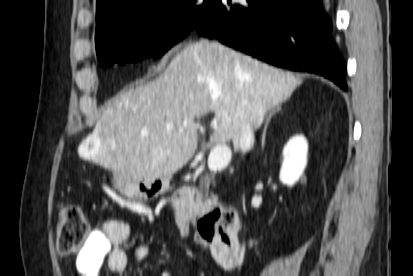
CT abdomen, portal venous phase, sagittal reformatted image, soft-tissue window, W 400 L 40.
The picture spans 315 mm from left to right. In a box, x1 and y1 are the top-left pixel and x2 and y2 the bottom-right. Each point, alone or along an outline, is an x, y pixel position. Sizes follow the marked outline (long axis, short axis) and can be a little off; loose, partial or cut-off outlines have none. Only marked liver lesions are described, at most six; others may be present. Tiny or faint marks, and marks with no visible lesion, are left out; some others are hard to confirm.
FINDINGS: This plane shows two marked liver lesions. (1) Hyperattenuating lesion, 17 x 13 mm, in the left lobe, within x1=79 y1=139 x2=98 y2=157. (2) Hyperattenuating lesion, in the liver, at (159, 155). Lesion 1's attenuation is about 180 HU; the adjacent liver is about 130 HU.
Impression: Multiple liver lesions, up to 1.7 cm here.